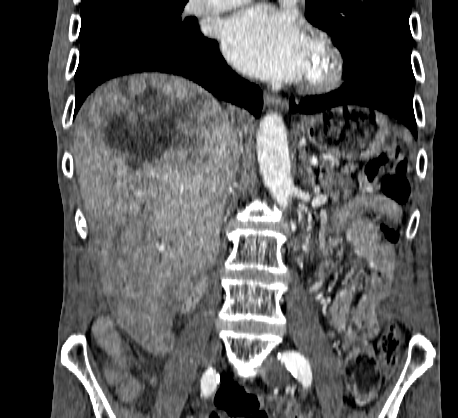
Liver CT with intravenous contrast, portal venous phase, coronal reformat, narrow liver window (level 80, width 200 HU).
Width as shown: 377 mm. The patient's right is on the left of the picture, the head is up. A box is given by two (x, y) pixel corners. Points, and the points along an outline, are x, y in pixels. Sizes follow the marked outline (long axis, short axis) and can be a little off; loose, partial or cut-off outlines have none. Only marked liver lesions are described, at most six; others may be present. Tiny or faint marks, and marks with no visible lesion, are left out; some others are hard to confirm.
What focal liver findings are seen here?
A large hypoattenuating lesion is seen mostly in the right hepatic lobe.
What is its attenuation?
Its attenuation is about 55 HU; the adjacent liver is about 85 HU. It is partially enhancing, ranging from about 20 to 95 HU.
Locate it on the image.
Location on the image: (149, 126).